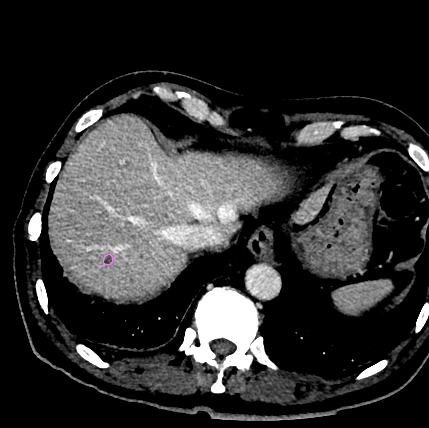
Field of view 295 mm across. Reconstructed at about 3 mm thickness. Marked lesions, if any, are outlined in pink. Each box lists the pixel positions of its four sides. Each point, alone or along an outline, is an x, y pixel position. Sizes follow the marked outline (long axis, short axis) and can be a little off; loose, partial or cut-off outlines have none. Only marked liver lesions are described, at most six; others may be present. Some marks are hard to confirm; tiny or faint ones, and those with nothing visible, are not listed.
CT of the upper abdomen with intravenous contrast, portal venous phase, axial image, liver window.
On this image: There is a hypoattenuating lesion in the right liver lobe, measuring about 6 mm. At this size it is too small to characterize.
Impression: Hypoattenuating lesion in the right liver lobe, up to 6 mm here.